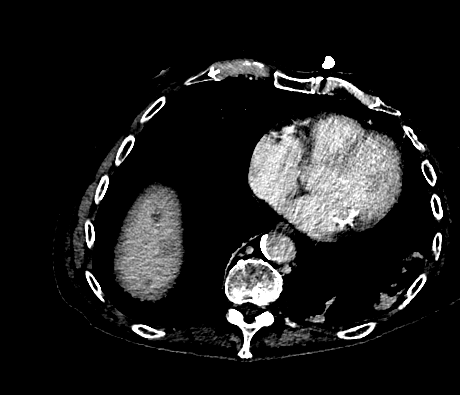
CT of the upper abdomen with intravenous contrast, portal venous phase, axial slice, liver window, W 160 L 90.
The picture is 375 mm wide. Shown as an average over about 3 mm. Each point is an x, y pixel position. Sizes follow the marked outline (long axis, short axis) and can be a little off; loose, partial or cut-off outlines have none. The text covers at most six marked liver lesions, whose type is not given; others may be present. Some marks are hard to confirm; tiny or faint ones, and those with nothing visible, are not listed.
Findings: Two marked liver lesions are seen on this slice. (1) Hypoattenuating lesion, in the right lobe, at (165, 249). (2) 0.8 cm hypoattenuating lesion in the right hepatic lobe, at (156, 216). Lesion 2 is too small to characterize. Lesion 1 is hypoattenuating to the liver parenchyma by about 20 HU (80 versus 100 HU).
Impression: Two liver lesions in the right lobe on this slice.